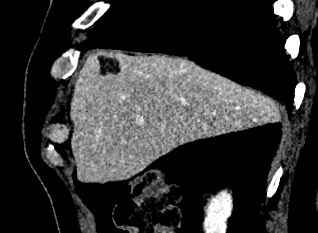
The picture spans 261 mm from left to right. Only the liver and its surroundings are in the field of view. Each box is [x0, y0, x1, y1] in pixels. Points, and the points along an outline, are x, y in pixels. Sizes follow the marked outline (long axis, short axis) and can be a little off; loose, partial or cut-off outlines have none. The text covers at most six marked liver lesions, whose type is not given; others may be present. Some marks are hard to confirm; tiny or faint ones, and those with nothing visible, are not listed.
Abdominal CT, portal venous phase, sagittal reconstruction, liver window.
This plane shows a hypoattenuating focal lesion in the right liver lobe, toward the front, about 2.1 x 1.7 cm. It is hypoattenuating to the liver parenchyma by about 100 HU (15 versus 115 HU). Its margin is well defined. Its edge follows 99,56 112,57 113,59 115,59 118,62 119,71 117,73 107,72 104,75 102,75 100,73.